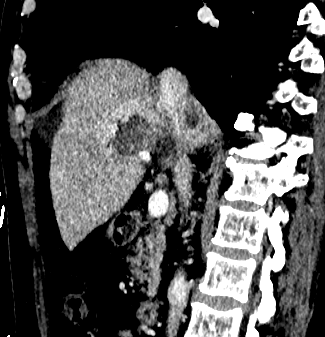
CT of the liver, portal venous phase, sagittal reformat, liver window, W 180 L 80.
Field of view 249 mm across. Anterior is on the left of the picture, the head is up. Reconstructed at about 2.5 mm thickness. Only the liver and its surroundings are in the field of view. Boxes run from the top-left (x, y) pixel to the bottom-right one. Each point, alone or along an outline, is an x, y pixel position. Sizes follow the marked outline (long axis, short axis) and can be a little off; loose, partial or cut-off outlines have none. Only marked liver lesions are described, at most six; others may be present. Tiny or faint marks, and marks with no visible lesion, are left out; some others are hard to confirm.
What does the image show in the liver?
This plane shows two marked liver lesions. (1) Hypoattenuating lesion in the liver, at (137, 137). (2) 21 x 15 mm oval poorly enhancing, hypoattenuating lesion in the liver, within (184, 103) to (202, 129).
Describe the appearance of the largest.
Lesion 1's attenuation is about 50 HU; the adjacent liver is about 100 HU. It is partially enhancing, ranging from about 15 to 95 HU.